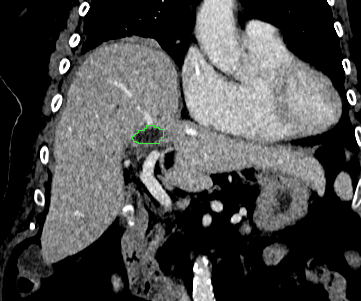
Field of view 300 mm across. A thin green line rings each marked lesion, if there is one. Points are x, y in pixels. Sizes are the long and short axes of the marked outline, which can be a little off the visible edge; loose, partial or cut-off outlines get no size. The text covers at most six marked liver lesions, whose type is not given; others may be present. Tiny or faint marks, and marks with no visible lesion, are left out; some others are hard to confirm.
Portal venous abdominal CT, coronal reformatted image, liver window, W 180 L 80.
Findings: An ovoid hypoattenuating focal lesion is seen in the liver; it measures about 25 x 15 mm on this plane. It is hypoattenuating to the liver parenchyma by about 65 HU (20 versus 85 HU).
IMPRESSION: Ovoid hypoattenuating focal lesion in the liver, up to 2.5 cm here.